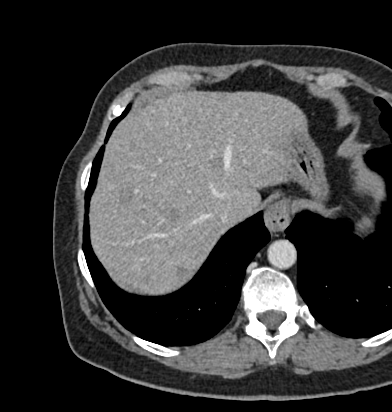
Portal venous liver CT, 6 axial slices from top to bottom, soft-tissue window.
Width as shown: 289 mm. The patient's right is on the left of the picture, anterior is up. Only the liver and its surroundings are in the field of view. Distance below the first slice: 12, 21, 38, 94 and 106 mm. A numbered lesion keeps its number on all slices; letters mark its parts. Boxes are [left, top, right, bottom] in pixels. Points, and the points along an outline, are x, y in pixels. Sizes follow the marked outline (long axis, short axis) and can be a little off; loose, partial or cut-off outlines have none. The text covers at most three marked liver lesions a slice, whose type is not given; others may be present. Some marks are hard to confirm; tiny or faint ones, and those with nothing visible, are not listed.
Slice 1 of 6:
This slice shows four marked liver lesions. (1) 1.4 x 1.3 cm rounded hypoattenuating lesion in the right lobe, within [117, 187, 133, 204]. (2) Round hypoattenuating, poorly enhancing lesion, 1.1 x 1.0 cm, in the right hepatic lobe, within [165, 208, 179, 220]. (3) Rounded hypoattenuating lesion, 1.1 x 0.9 cm, in the liver, within [210, 157, 223, 168]. Lesion 1 is hypoattenuating to the liver parenchyma by about 20 HU (65 versus 85 HU).
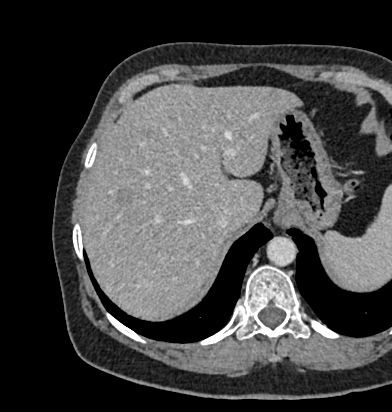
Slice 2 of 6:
This slice shows two marked liver lesions. (1) Round hypoattenuating lesion, 1.3 x 1.3 cm, in the right liver lobe, within [116, 188, 132, 204]. (4) Hypoattenuating lesion, in the right hepatic lobe, anteriorly, at (147, 134). Lesion 1 is hypoattenuating to the liver parenchyma by about 20 HU (65 versus 85 HU).
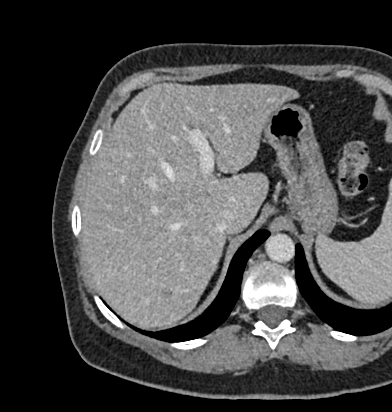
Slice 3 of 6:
(5) Hypoattenuating lesion in the right liver lobe, posteriorly, about 0.8 cm. It is too small to characterize. Its bounding box is [162, 289, 171, 297].
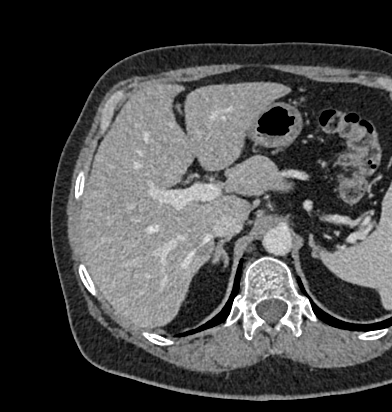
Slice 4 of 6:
(6) There is a hypoattenuating lesion in the right hepatic lobe, measuring about 1.2 x 1.0 cm. Its attenuation is about 65 HU; the adjacent liver is about 90 HU. Its bounding box is [195, 245, 209, 257].
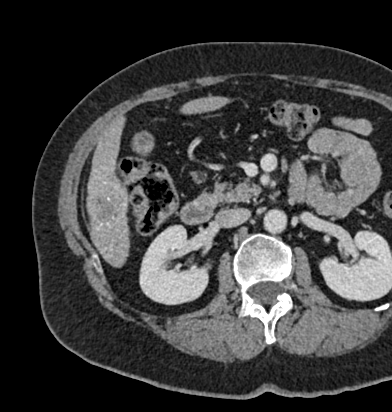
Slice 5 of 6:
(7) Poorly enhancing, hypoattenuating lesion in the right liver lobe. It is larger on the slices below. Its attenuation is about 60 HU; the adjacent liver is about 100 HU. Location on the image: (107, 209).
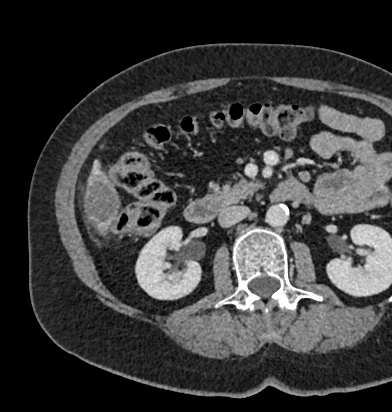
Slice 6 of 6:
(7) A round lesion is seen in the right lobe; it measures about 3.0 x 2.6 cm on this slice. Location on the image: [84, 182, 118, 221].
Conclusion: More than 15 liver lesions are marked in the scan.